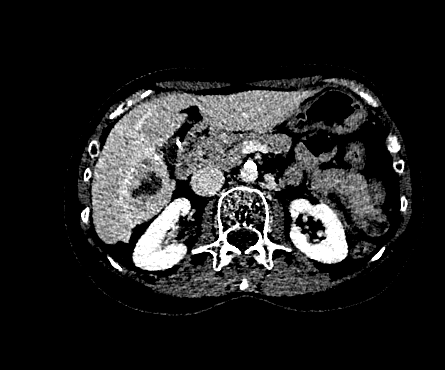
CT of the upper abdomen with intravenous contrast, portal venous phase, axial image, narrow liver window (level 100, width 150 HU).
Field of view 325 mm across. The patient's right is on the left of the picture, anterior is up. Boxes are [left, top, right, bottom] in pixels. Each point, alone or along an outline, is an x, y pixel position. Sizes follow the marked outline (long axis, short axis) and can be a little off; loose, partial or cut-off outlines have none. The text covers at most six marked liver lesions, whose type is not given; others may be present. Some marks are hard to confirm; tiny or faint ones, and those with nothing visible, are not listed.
There is a hypoattenuating lesion in the right hepatic lobe. It measures about 95 HU against about 120 HU in the liver around it. It enhances only in part, measuring from about 30 to 135 HU. It lies at (148, 178).